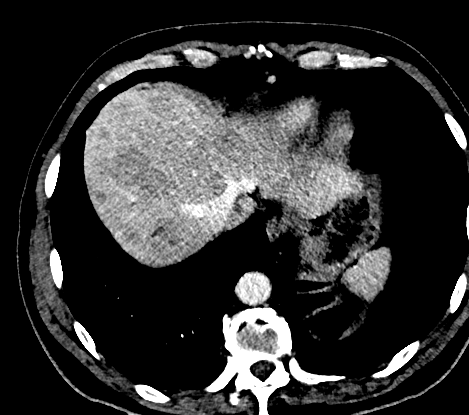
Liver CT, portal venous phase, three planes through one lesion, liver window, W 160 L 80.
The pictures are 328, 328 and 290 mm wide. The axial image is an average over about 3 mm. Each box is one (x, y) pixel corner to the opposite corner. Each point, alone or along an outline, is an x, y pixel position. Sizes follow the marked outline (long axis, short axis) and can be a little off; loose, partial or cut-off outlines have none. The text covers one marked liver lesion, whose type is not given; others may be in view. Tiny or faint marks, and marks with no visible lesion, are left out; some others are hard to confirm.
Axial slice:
Oval mildly hypoattenuating lesion mainly in the right lobe, about 48 x 28 mm. It is hypoattenuating to the liver parenchyma by about 15 HU (90 versus 105 HU). Its bounding box is (102, 146) to (166, 197).
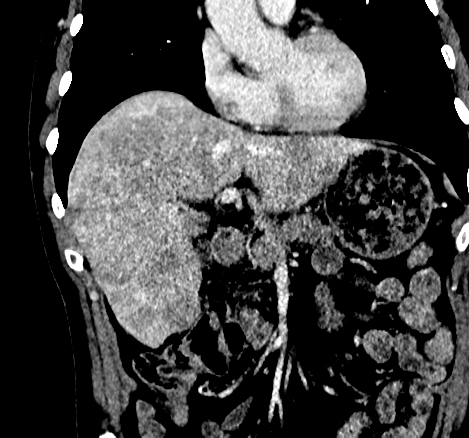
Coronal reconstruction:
Location on the image: (131, 146).
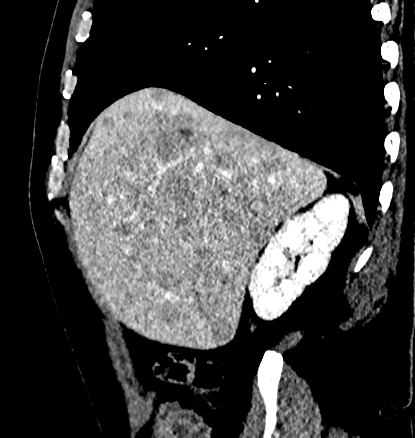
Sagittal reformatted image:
36 x 31 mm. Its bounding box is (156, 114) to (194, 161).
IMPRESSION: Oval mildly hypoattenuating lesion mainly in the right lobe.